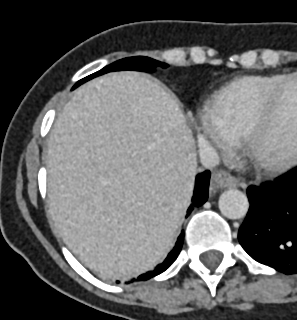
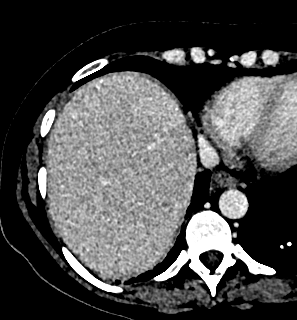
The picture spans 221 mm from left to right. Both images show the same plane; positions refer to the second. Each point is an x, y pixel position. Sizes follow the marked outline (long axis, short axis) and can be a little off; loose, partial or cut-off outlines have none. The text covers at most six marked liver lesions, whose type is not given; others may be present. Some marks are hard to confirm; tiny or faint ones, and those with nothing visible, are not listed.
Portal venous liver CT, axial image, soft-tissue window, then liver window.
- Findings: This slice shows a hypoattenuating focal lesion in the liver, about 0.3 cm. At this size it is too small to characterize.
- Position: (165, 204).
- Impression: Hypoattenuating focal lesion, 3 mm, in the liver.